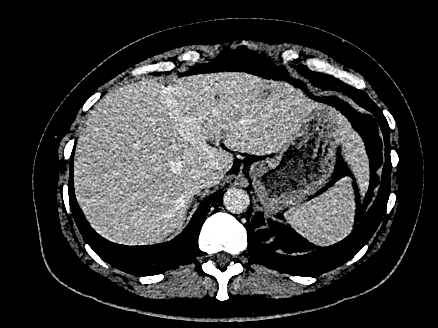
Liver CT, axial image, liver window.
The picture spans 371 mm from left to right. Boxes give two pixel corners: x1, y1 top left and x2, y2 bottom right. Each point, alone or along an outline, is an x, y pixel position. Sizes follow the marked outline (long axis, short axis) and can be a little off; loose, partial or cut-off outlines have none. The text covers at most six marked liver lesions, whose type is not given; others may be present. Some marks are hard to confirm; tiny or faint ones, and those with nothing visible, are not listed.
Two focal liver lesions are marked on this slice. (1) Hypoattenuating lesion, in the left hepatic lobe, at (266, 91). (2) 3 mm hypoattenuating focal lesion in the left lobe, within x1=216 y1=95 x2=218 y2=97. Lesion 2 is too small to characterize. Lesion 1 is hypoattenuating to the liver parenchyma by about 20 HU (65 versus 85 HU).